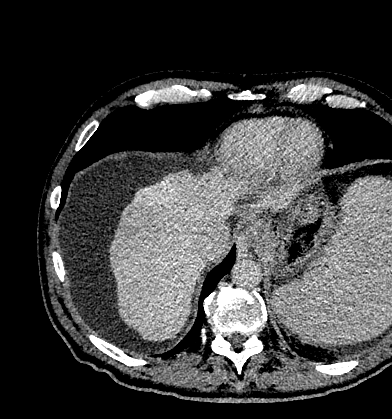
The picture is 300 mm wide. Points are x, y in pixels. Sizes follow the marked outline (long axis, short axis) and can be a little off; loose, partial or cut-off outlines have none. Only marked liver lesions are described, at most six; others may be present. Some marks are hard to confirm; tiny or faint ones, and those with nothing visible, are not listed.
CT abdomen, axial image, liver window.
No focal liver lesion is marked on this slice.